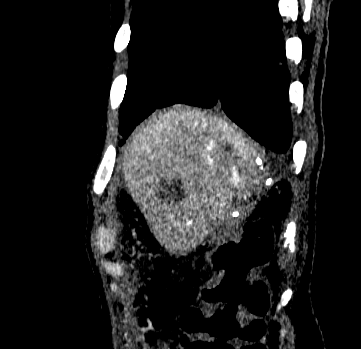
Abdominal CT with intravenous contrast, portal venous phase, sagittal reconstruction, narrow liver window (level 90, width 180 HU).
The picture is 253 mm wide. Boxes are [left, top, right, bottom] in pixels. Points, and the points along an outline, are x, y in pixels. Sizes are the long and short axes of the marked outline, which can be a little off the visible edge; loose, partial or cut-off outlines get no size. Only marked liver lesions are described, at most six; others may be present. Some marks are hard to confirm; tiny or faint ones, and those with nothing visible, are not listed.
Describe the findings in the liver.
This plane shows a round hypoattenuating, poorly enhancing lesion in the right liver lobe, about 22 by 18 mm.
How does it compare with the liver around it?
It measures about 45 HU against about 90 HU in the liver around it.
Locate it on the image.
Its edge follows 162,180 181,181 186,193 184,199 181,202 175,204 162,202 157,196 157,187.